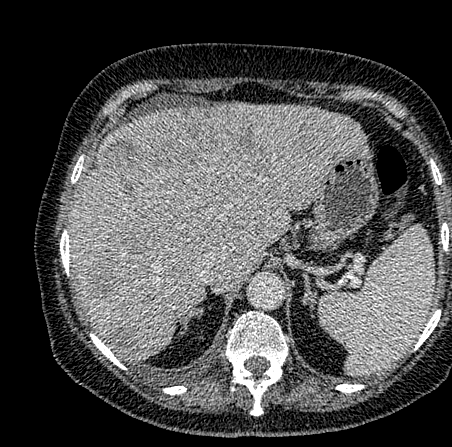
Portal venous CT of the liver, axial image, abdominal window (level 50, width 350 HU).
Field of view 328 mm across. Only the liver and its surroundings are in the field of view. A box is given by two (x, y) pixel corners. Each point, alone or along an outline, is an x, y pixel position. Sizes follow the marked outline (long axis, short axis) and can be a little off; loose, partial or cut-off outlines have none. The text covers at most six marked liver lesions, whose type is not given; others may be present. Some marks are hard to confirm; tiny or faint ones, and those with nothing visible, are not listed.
At least three marked liver lesions are seen on this slice. (1) Hypoattenuating mass lesion mainly in the right lobe, at (122, 155). It is larger on the slices below. (2) Hypoattenuating focal lesion in the right hepatic lobe, at (103, 280). (3) Hypoattenuating lesion, in the right lobe, toward the back, at (118, 328). Lesion 1 measures about 70 HU against about 90 HU in the liver around it. It may consist of adjoining lesions.